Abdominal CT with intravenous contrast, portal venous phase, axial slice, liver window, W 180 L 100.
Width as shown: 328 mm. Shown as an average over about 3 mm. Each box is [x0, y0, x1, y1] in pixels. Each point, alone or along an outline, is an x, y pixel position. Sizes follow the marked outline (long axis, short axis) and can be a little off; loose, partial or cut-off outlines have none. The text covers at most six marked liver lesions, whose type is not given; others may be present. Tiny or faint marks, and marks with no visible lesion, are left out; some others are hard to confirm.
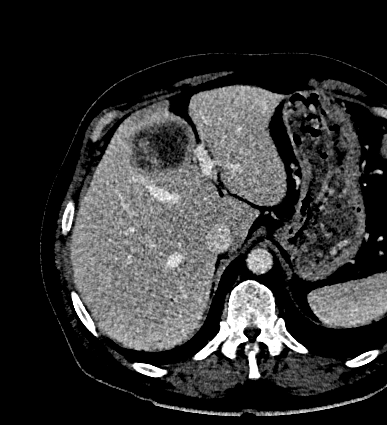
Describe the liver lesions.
A hypoattenuating lesion is seen in the liver; it measures about 56 x 42 mm on this slice.
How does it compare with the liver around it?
It measures about 45 HU against about 110 HU in the liver around it. It enhances only in part, measuring from about 20 to 80 HU.
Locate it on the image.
Its bounding box is [131, 121, 190, 172].